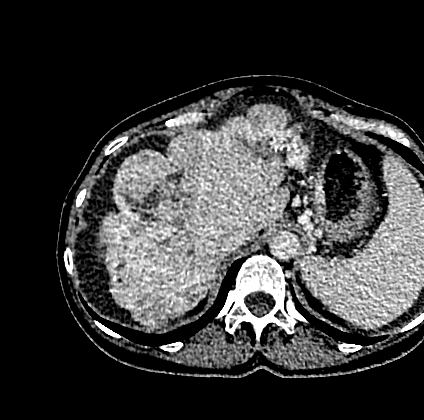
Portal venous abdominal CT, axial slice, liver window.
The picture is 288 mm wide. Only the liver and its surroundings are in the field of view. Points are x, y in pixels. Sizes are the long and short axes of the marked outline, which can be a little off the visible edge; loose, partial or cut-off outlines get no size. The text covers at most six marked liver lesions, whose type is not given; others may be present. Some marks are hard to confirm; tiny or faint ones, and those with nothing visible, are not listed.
At least two marked liver lesions are seen on this slice. (1) Large lobulated faintly hypoattenuating mass mostly in the right hepatic lobe, at (155, 192). (2) Hypoattenuating lesion, in the right liver lobe, at (192, 296). Lesion 1 measures about 80 HU against about 95 HU in the liver around it. It is partially enhancing, ranging from about 35 to 110 HU. It could be a cluster of lesions or two adjacent lesions that have merged.